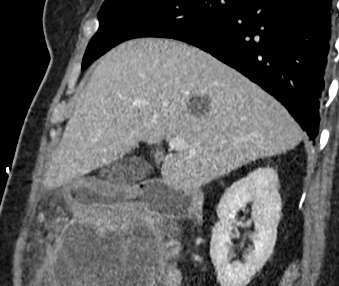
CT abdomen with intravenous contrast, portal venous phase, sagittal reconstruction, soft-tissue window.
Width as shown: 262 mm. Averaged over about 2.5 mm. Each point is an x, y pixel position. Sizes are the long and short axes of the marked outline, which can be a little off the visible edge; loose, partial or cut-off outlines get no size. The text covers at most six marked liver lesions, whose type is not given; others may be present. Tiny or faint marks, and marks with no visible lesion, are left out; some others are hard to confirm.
There is a round hypoattenuating lesion in the right lobe, measuring about 18 by 16 mm. It measures about 5 HU against about 85 HU in the liver around it. It is well circumscribed.